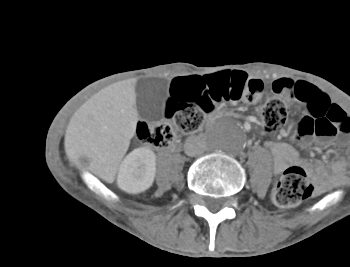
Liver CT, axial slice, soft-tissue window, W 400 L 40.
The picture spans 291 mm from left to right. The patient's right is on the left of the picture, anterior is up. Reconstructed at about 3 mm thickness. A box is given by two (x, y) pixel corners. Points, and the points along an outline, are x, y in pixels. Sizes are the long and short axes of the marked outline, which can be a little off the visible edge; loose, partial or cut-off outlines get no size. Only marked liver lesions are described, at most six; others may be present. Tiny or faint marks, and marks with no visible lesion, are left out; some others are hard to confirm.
Hypoattenuating lesion in the right liver lobe, about 9 mm. It is too small to characterize. Outline: (82, 156) (85, 156) (89, 159) (89, 163) (87, 165) (83, 165) (80, 162) (79, 159).